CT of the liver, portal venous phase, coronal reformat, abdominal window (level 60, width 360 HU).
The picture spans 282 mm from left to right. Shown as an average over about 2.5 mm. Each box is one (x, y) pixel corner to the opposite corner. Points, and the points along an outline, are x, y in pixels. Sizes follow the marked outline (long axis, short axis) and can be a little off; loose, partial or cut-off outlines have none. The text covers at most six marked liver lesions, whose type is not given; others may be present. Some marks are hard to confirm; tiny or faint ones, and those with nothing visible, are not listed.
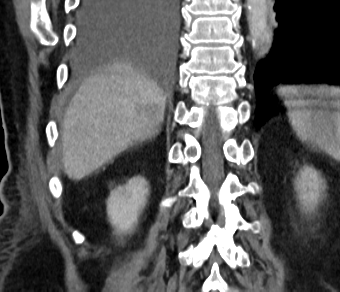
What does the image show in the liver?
There is a hypoattenuating lesion in the right lobe, measuring about 21 by 13 mm.
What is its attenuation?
Its attenuation is about 65 HU; the adjacent liver is about 95 HU.
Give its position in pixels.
It lies within (138, 104) to (160, 122).